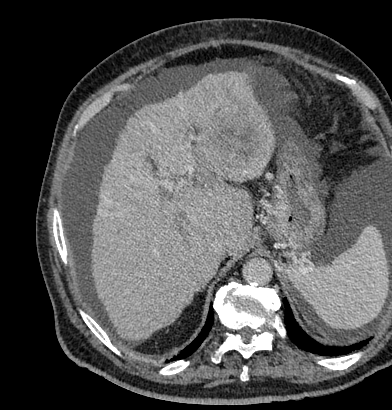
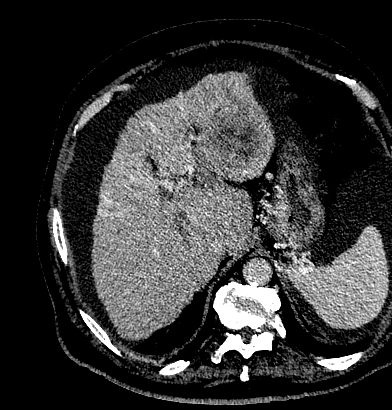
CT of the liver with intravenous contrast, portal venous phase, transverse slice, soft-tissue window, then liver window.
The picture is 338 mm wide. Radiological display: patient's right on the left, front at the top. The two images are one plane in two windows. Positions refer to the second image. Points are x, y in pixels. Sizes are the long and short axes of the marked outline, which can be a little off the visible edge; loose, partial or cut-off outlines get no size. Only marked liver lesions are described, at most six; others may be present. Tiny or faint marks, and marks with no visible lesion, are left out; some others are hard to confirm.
Findings: This slice shows two marked liver lesions. (1) Large hypoattenuating mass, in the left liver lobe, at (232, 140). (2) Hypoattenuating lesion, in the liver, at (179, 219). Lesion 1 measures about 65 HU against about 85 HU in the liver around it.
Conclusion: Multiple liver lesions.